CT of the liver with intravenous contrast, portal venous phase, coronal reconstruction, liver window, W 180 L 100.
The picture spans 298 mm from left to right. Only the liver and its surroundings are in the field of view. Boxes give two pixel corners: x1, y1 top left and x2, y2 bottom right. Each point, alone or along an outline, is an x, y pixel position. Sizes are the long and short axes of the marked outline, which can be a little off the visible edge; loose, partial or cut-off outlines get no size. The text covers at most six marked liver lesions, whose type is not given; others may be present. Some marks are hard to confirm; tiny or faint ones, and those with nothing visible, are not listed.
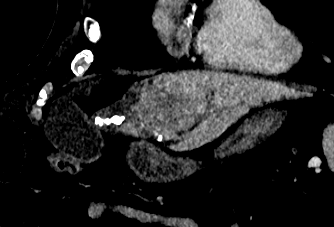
{"findings": "A large heterogeneous mass is seen in the liver, subcapsular.", "appearance": "Its attenuation is heterogeneous, from about 35 to 135 HU. It could be a cluster of lesions or two adjacent lesions that have merged. A markedly hyperattenuating focus of over 1000 HU lies within it at (114, 119).", "position": "(169, 115).", "impression": "Large heterogeneous mass in the liver on this plane."}